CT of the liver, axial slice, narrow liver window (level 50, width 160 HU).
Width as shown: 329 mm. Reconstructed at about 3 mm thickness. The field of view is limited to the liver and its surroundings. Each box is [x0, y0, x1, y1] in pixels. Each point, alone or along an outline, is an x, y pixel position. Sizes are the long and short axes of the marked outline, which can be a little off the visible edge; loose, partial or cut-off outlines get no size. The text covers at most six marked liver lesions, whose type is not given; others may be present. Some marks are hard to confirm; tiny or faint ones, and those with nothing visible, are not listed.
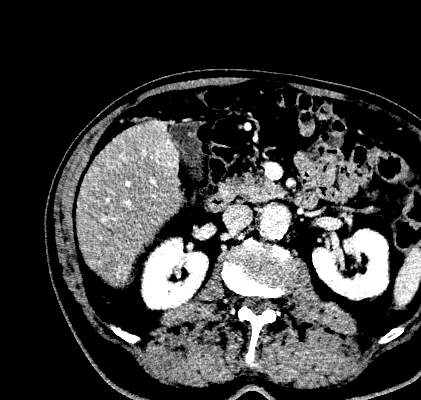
FINDINGS: This slice shows a faintly hyperattenuating lesion in the liver. Its attenuation is about 90 HU; the adjacent liver is about 75 HU. Location on the image: (166, 154).
IMPRESSION: Faintly hyperattenuating lesion in the liver on this slice.